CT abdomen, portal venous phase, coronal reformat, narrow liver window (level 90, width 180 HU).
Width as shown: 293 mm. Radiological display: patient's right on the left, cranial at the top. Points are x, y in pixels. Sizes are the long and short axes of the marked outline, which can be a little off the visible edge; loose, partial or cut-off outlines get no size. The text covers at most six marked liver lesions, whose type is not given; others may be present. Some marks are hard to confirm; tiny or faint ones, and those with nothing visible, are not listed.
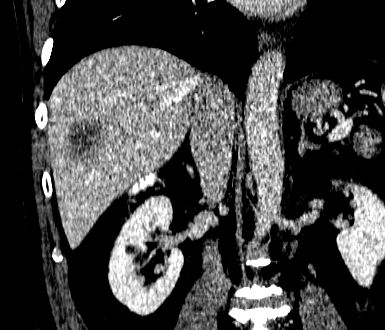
FINDINGS: A hypoattenuating lesion is seen in the right hepatic lobe; it measures about 37 by 30 mm on this plane. It measures about 65 HU against about 110 HU in the liver around it.
Conclusion: Hypoattenuating lesion, 3.7 cm, in the right hepatic lobe.